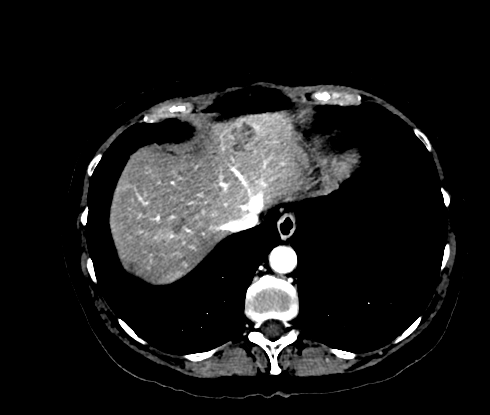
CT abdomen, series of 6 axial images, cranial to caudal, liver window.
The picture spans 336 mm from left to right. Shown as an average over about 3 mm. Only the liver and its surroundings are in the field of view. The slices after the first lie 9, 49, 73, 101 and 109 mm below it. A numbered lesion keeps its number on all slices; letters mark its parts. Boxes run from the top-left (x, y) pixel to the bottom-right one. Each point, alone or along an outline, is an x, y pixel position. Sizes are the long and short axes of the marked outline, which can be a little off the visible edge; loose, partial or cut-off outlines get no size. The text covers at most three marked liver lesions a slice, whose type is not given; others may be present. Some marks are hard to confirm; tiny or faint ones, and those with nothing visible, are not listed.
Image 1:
(1) This slice shows a hypoattenuating lesion in the left liver lobe, about 19 by 12 mm. It measures about 80 HU against about 100 HU in the liver around it. Its bounding box is (232, 124) to (254, 148).
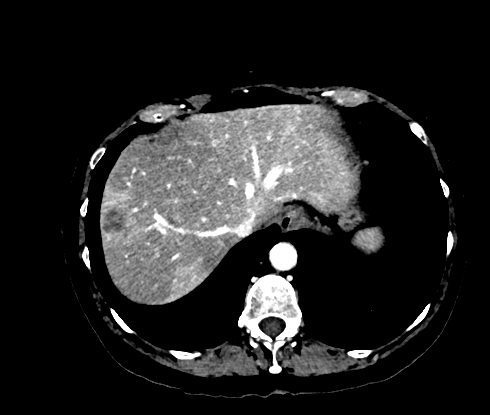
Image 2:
(2) A round hypoattenuating lesion is seen in the right hepatic lobe, abutting the liver capsule; it measures about 18 by 16 mm on this slice. It is hypoattenuating to the liver parenchyma by about 35 HU (65 versus 100 HU). Position: (102, 209) to (127, 231).
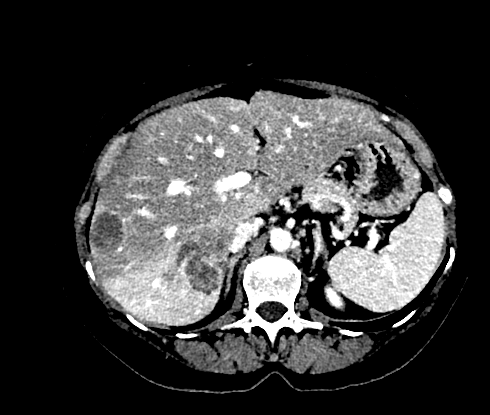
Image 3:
This slice shows three marked areas, which belong to two liver lesions. (3a) Ovoid hypoattenuating part, 47 by 35 mm, mostly in the right hepatic lobe, within (176, 229) to (231, 294). (4) Hypoattenuating lesion, 28 by 23 mm, in the right liver lobe, abutting the liver capsule, within (90, 212) to (123, 252). (3b) Hypoattenuating part in the right hepatic lobe, posteriorly, at (170, 276). Part 3a measures about 80 HU against about 110 HU in the liver around it. It is heterogeneous, ranging from about 50 to 115 HU.
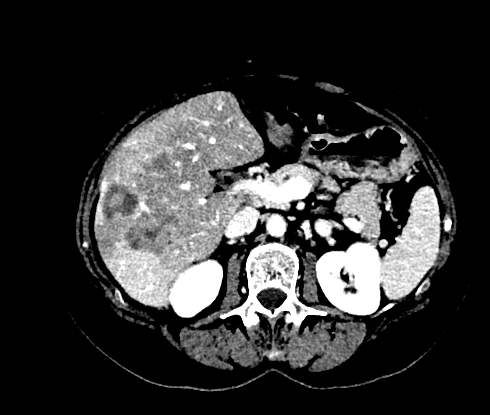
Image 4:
There are three marked areas on this slice; they are parts of two liver lesions. (5a) Faintly hypoattenuating part, 42 by 31 mm, in the right lobe, within (125, 205) to (183, 253). (5b) 26 by 22 mm hypoattenuating part in the right liver lobe, within (101, 184) to (138, 218). (6) Oval hypoattenuating focal lesion, in the right liver lobe, at (159, 163). It is larger on the slices below. Part 5a's attenuation is about 85 HU; the adjacent liver is about 100 HU.
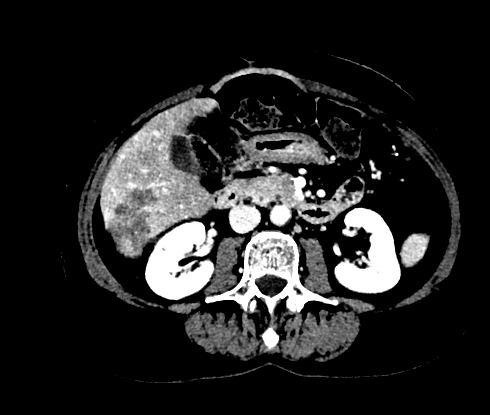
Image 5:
(5) There is a hypoattenuating lesion in the right lobe, abutting the liver capsule, measuring about 45 by 30 mm. It is hypoattenuating to the liver parenchyma by about 30 HU (80 versus 110 HU). Its attenuation is heterogeneous, from about 60 to 115 HU. Its bounding box is (108, 189) to (156, 251).
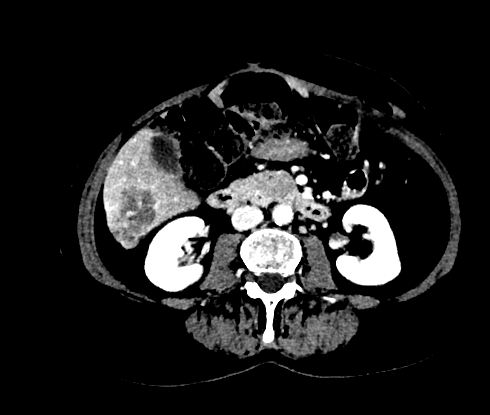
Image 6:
(5) Ovoid hypoattenuating mass in the right lobe, about 41 by 27 mm. Its attenuation is about 80 HU; the adjacent liver is about 115 HU. Its attenuation is heterogeneous, from about 60 to 115 HU. It lies within (110, 189) to (155, 246).
IMPRESSION: These slices show six marked liver lesions in both lobes. The largest spans 60 mm transverse, 53 mm anteroposterior and 66 mm craniocaudal, volume about 56 mL.